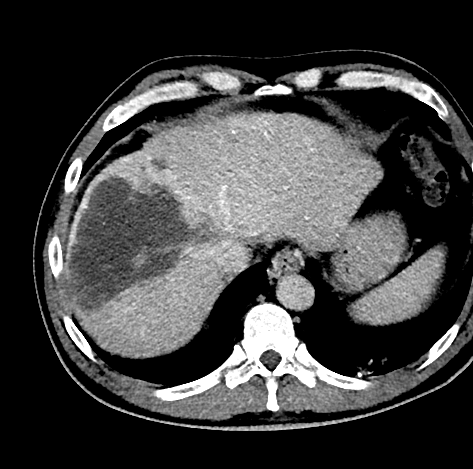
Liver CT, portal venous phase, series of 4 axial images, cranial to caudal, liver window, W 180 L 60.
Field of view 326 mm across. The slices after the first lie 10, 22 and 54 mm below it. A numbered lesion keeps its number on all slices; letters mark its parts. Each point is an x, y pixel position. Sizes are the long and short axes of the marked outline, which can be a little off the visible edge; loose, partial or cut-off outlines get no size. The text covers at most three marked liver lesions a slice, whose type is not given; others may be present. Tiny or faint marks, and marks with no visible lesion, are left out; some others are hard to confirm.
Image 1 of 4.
Two focal liver lesions are marked on this slice. (1) 111 by 76 mm hypoattenuating mass lesion mainly in the right lobe, at (126, 236). (2) Hypoattenuating, poorly enhancing lesion, 10 by 8 mm, in the liver, at (160, 164). Lesion 1 measures about 30 HU against about 85 HU in the liver around it.
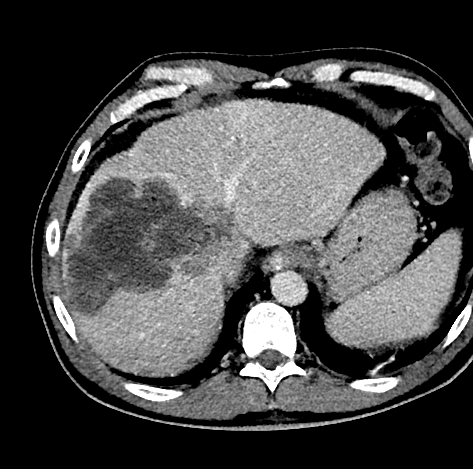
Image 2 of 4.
(1) Hypoattenuating lesion mainly in the right lobe, about 128 by 83 mm. Its attenuation is about 30 HU; the adjacent liver is about 85 HU.
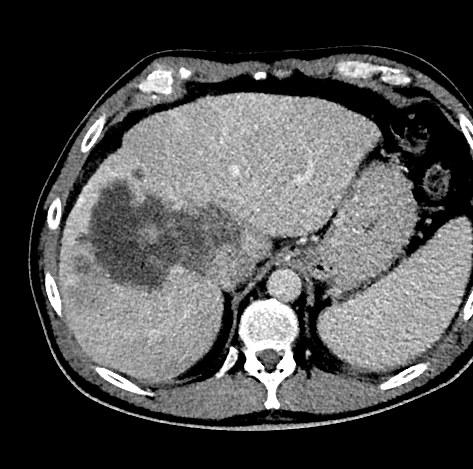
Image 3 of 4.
Two marked liver lesions are seen on this slice. (1) Hypoattenuating, poorly enhancing mass, 128 by 73 mm overall, mainly in the right lobe, at (133, 242). (3) Hypoattenuating focal lesion, 8 mm, in the right hepatic lobe, at (138, 173). Lesion 3 is too small to characterize. Lesion 1 is hypoattenuating to the liver parenchyma by about 50 HU (35 versus 85 HU). It could be a cluster of lesions or two adjacent lesions that have merged.
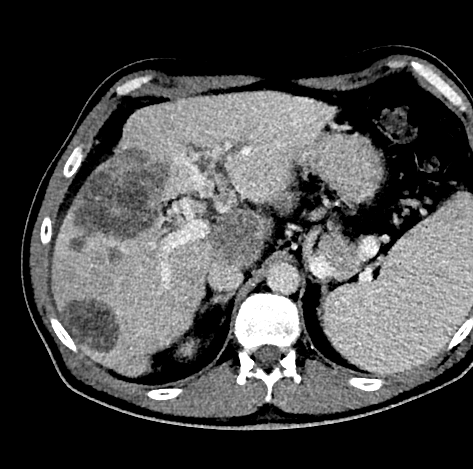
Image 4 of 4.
There are four marked areas on this slice; they are parts of two liver lesions. (1a) Poorly enhancing, hypoattenuating part, 88 by 54 mm, mostly in the right hepatic lobe, at (121, 200). (4) Oval hypoattenuating lesion, 45 by 32 mm, in the right liver lobe, at (92, 323). (1b) 38 by 36 mm hypoattenuating part in the liver, at (234, 237). Part 1a measures about 40 HU against about 85 HU in the liver around it.
Impression: These slices show four marked liver lesions. The largest is 15.2 x 11.7 x 14.6 cm in extent (transverse x anteroposterior x craniocaudal), about 530 mL.